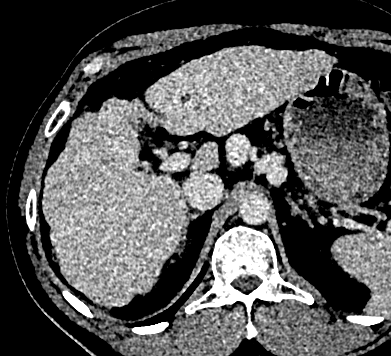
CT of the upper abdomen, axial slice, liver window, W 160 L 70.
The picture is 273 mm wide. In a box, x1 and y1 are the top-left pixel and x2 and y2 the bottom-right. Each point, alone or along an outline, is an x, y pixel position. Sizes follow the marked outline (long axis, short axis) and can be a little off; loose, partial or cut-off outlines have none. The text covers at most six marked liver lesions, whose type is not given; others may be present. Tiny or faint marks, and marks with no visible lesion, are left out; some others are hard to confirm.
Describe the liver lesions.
Hypoattenuating lesion in the liver. This slice passes near its lower end.
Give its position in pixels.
Location on the image: (185, 98).